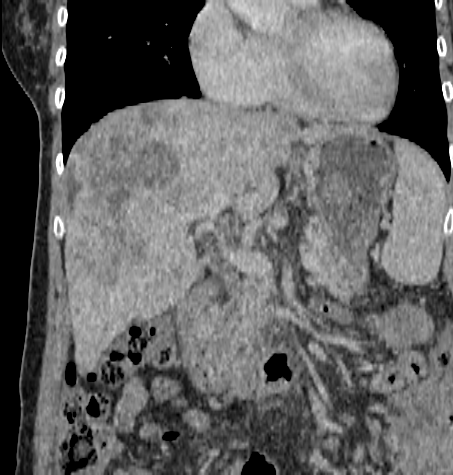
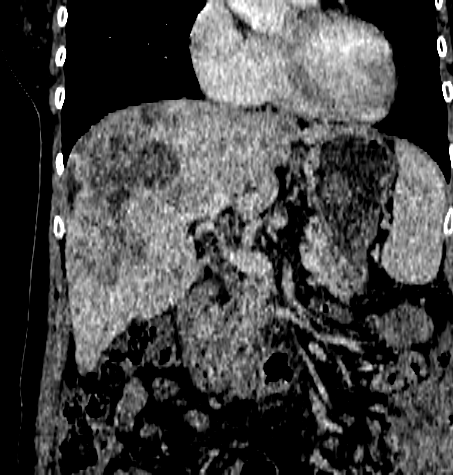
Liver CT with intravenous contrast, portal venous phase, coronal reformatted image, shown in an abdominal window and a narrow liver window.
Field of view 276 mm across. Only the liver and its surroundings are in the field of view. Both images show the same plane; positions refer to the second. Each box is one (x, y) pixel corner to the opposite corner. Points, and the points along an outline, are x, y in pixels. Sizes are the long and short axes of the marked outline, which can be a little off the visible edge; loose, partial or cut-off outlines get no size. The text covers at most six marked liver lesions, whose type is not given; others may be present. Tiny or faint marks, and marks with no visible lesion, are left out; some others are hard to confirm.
FINDINGS: A large hypoattenuating lesion is seen in the right liver lobe. It measures about 55 HU against about 95 HU in the liver around it. It is partially enhancing, ranging from about 25 to 85 HU. It could be a cluster of lesions or two adjacent lesions that have merged. It lies at (124, 157).
Conclusion: Large hypoattenuating lesion in the right liver lobe on this plane.